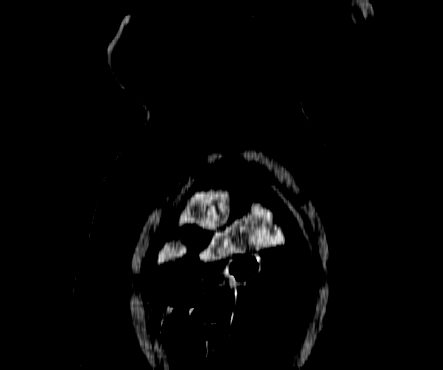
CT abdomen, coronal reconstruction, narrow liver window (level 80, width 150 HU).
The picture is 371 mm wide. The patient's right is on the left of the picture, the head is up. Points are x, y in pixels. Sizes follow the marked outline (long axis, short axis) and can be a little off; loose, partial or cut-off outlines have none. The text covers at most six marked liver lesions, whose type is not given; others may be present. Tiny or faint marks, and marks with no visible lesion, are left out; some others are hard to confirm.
- Findings: One marked liver lesion appears as two separate parts on this plane. (1a) Large part in the left hepatic lobe, at (211, 212). (1b) Part, in the left liver lobe, at (180, 249).
- Appearance: Part 1a is heterogeneous, ranging from about 25 to 110 HU. It could be a cluster of lesions or two adjacent lesions that have merged.